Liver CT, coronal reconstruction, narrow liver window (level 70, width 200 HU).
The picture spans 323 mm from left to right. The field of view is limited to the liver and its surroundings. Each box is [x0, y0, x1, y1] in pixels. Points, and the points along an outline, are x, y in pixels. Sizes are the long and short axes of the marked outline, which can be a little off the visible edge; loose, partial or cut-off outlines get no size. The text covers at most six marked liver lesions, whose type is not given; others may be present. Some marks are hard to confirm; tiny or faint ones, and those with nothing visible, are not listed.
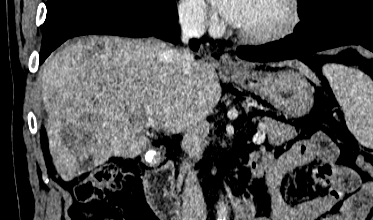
At least three marked liver lesions are seen on this plane. (1) Hypoattenuating lesion, in the right liver lobe, at (83, 135). (2) 1.8 x 1.6 cm rounded slightly hypoattenuating lesion in the right hepatic lobe, outline 132,110 139,110 145,113 147,119 143,127 138,128 134,127 131,124 129,120 129,113. (3) 2.0 x 0.9 cm hypoattenuating lesion in the right hepatic lobe, outline 96,43 102,43 104,45 103,49 99,52 92,54 91,57 86,58 84,57 84,52 86,50 90,50. Lesion 1's attenuation is about 65 HU; the adjacent liver is about 85 HU.